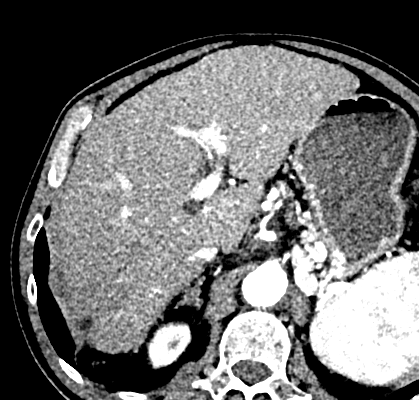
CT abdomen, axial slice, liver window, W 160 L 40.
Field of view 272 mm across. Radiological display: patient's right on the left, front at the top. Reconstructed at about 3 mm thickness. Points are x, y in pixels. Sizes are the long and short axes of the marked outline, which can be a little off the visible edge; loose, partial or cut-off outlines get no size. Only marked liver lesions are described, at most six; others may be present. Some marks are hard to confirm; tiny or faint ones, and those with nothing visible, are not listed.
Description: Two focal liver lesions are marked on this slice. (1) Hypoattenuating focal lesion, 11 x 10 mm, in the right liver lobe, toward the back, at (85, 324). (2) Hypoattenuating lesion, 10 x 9 mm, in the liver, at (191, 207). Lesion 1 is hypoattenuating to the liver parenchyma by about 55 HU (-10 versus 45 HU).
Summary: Multiple liver lesions, up to 1.1 cm here.